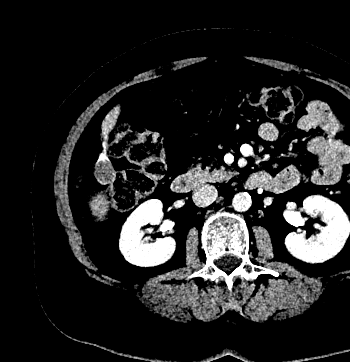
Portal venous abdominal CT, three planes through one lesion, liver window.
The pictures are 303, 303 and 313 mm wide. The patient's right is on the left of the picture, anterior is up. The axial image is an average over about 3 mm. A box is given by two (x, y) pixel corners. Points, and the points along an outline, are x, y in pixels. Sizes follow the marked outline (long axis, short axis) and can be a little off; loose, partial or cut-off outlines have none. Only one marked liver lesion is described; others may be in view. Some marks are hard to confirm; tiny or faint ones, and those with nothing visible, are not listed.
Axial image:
This slice shows a lesion in the right hepatic lobe, about 19 x 14 mm. Its bounding box is (96, 161)-(111, 182).
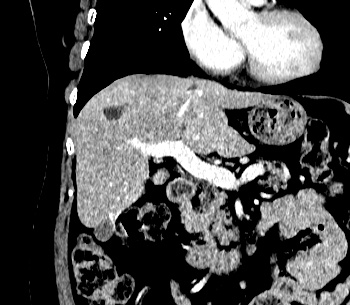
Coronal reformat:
20 x 14 mm. Location on the image: (96, 220)-(112, 239).
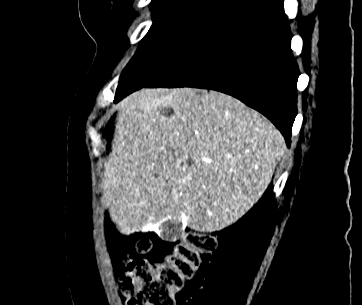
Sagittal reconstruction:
22 x 20 mm. Its bounding box is (160, 220)-(182, 239).
Impression: Lesion in the right hepatic lobe.